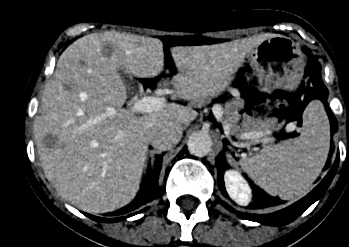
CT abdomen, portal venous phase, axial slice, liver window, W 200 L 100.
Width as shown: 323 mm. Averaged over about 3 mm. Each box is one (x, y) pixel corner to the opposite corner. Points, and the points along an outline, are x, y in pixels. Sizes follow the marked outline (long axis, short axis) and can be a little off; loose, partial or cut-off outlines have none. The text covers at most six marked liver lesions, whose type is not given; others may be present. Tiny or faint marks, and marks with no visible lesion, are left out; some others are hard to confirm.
- Findings: At least four marked liver lesions are seen on this slice. (1) 1.6 x 1.5 cm rounded hypoattenuating focal lesion in the right liver lobe, outline 48,133 57,136 58,142 55,147 48,148 44,146 42,142 42,138 44,135. (2) Rounded hypoattenuating focal lesion, 1.4 x 1.2 cm, in the liver, outline 107,42 111,43 113,46 113,51 111,55 108,57 104,56 101,53 101,48 103,44. (3) Hypoattenuating lesion, 1.2 x 0.9 cm, in the right hepatic lobe, anteriorly, outline 69,81 75,85 74,88 71,90 67,90 63,86 64,83. (4) Hypoattenuating focal lesion, 0.5 cm, in the right liver lobe, toward the front, outline 80,61 83,61 84,64 81,64. Lesion 4 is too small to characterize.
- Appearance: Lesion 1 measures about 80 HU against about 110 HU in the liver around it.
- Impression: Multiple liver lesions, up to 1.6 cm here. All are hypoattenuating to the liver.